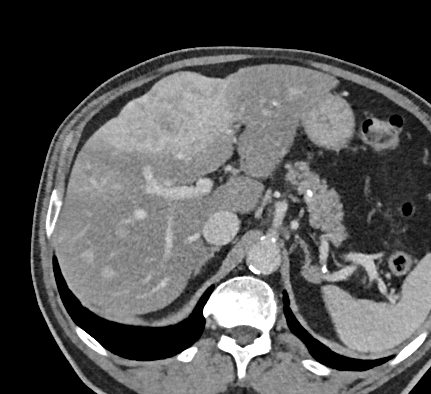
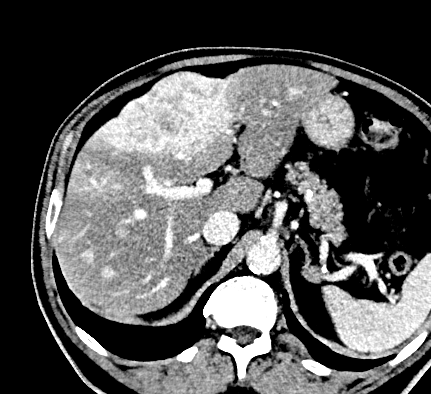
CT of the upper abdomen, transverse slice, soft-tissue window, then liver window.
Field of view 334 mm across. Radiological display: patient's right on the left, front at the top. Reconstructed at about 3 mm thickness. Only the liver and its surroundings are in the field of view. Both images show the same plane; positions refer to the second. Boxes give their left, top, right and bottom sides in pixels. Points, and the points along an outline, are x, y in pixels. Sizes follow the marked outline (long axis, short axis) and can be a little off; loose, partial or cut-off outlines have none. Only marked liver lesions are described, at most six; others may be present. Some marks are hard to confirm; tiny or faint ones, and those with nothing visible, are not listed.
There are at least five marked areas on this slice; they are parts of at least four liver lesions. (1a) Part, mainly in the left lobe, abutting the liver capsule, at (178, 98). (1b) Part in the liver, at (145, 132). (2) 10 by 10 mm hyperattenuating lesion in the right hepatic lobe, toward the back, within left=82, top=250, right=93, bottom=262. (3) Hyperattenuating lesion, 8 mm, in the right liver lobe, toward the back, within left=102, top=268, right=111, bottom=278. (4) Hyperattenuating lesion, in the right lobe, at (122, 232).